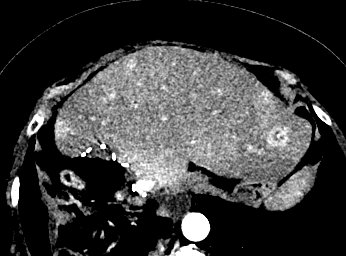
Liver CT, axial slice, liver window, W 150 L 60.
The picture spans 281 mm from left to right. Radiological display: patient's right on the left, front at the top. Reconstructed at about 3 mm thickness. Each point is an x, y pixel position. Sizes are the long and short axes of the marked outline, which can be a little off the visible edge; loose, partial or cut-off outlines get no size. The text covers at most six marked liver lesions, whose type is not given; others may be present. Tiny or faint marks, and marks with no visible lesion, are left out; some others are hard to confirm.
Findings: Two focal liver lesions are marked on this slice. (1) Slightly hyperattenuating lesion, in the liver, at (278, 137). This slice passes near its upper end. (2) Rounded hyperattenuating lesion, 1.0 x 0.9 cm, in the liver, at (130, 63). Lesion 1 is hyperattenuating to the liver parenchyma by about 15 HU (85 versus 70 HU).
Conclusion: Multiple liver lesions.